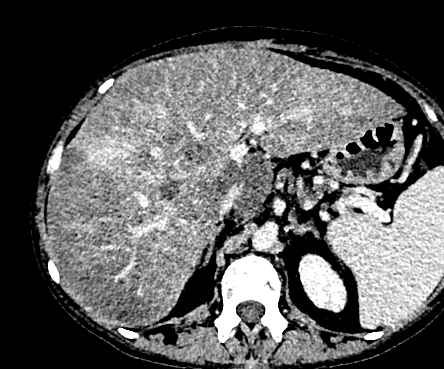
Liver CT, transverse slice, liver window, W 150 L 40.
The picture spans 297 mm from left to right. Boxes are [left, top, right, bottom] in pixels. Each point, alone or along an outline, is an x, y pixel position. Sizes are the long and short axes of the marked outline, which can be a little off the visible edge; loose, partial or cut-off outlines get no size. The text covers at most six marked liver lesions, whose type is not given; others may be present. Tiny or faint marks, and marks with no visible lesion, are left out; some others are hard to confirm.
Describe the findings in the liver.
There are at least eight marked areas on this slice; they are parts of at least two liver lesions. (1a) Slightly hypoattenuating part in the right liver lobe, toward the back, at (130, 308). (2a) Mildly hypoattenuating part in the liver, at (172, 143). (1b) Lobulated slightly hypoattenuating part in the liver, at (246, 175). (2b) Heterogeneous part mostly in the right hepatic lobe, at (112, 117). (1c) Slightly hypoattenuating part in the right liver lobe, at (71, 170). (2c) Faintly hypoattenuating part in the liver, at (137, 89).
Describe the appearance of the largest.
Part 1a measures about 30 HU against about 45 HU in the liver around it. Its outline is notched, as when neighboring lesions touch.